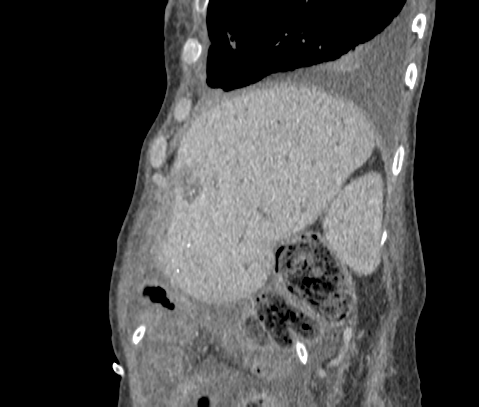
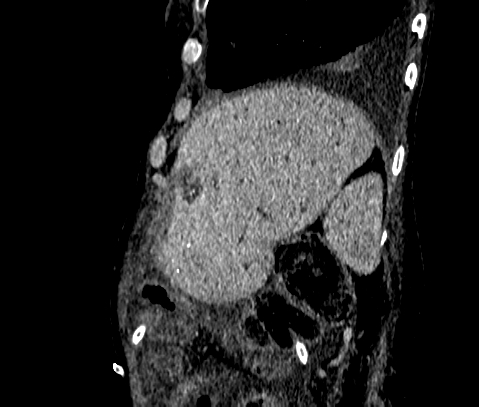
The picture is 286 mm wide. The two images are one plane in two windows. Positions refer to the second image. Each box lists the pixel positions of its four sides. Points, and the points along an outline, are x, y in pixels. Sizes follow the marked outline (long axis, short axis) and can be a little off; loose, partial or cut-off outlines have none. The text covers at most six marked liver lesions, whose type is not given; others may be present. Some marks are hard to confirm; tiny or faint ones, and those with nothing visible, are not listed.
CT of the upper abdomen, portal venous phase, sagittal reformatted image, soft-tissue window, then liver window.
Findings: A hypoattenuating, poorly enhancing lesion is seen in the liver; it measures about 21 by 14 mm on this plane. It is hypoattenuating to the liver parenchyma by about 40 HU (60 versus 100 HU). Outline: (181, 167) (188, 169) (202, 186) (199, 195) (193, 200) (187, 200) (178, 190) (175, 177) (176, 172).
Summary: Hypoattenuating, poorly enhancing lesion, 2.1 cm, in the liver.